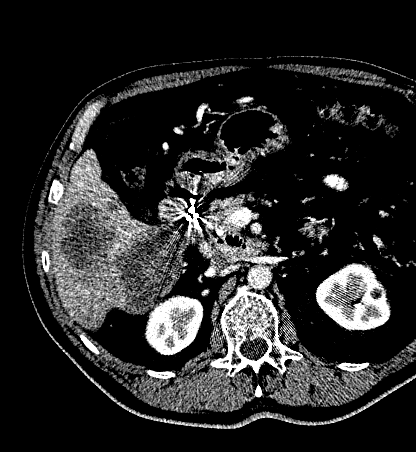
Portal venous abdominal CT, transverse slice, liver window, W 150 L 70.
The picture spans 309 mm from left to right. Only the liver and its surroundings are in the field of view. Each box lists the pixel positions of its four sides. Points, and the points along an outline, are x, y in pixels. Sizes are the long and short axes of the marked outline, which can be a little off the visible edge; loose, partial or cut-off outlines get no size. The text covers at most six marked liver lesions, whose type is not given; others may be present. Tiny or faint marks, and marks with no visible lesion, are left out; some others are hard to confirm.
Findings: One marked liver lesion appears as two separate parts on this slice. (1a) 68 x 47 mm oval hypoattenuating, poorly enhancing part in the right liver lobe, abutting the liver capsule, outline (152, 228) (169, 229) (174, 234) (179, 243) (179, 257) (182, 268) (171, 286) (156, 301) (141, 311) (133, 312) (126, 307) (124, 284) (114, 260) (118, 255) (126, 251) (137, 237). (1b) Poorly enhancing, hypoattenuating part, in the right hepatic lobe, at (89, 233). Part 1a's attenuation is about 40 HU; the adjacent liver is about 80 HU.